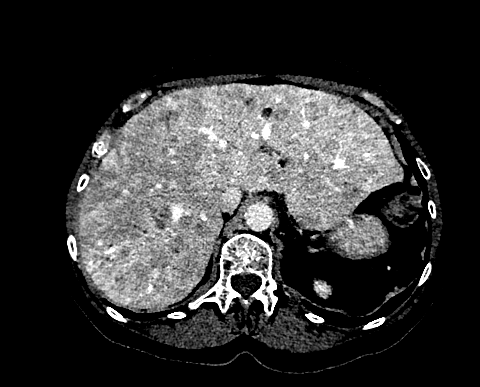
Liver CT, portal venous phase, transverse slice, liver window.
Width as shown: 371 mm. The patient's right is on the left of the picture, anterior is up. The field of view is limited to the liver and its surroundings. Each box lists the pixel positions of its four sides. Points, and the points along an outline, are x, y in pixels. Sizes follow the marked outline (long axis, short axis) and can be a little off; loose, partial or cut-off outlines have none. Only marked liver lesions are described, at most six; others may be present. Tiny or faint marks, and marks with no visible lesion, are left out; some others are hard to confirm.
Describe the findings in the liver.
At least eight marked liver lesions are seen on this slice. (1) 18 by 17 mm rounded hypoattenuating focal lesion in the right liver lobe, within left=151, top=206, right=171, bottom=228. (2) Hypoattenuating lesion in the left lobe, at (237, 94). (3) Lobulated hypoattenuating focal lesion in the liver, at (167, 117). (4) Faintly hypoattenuating lesion in the right lobe, posteriorly, at (189, 268). It is larger on the slices below. (5) Hypoattenuating lesion in the liver, at (186, 222). (6) Hypoattenuating focal lesion, in the left liver lobe, at (272, 174).
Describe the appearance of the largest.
Lesion 1's attenuation is about 90 HU; the adjacent liver is about 115 HU.